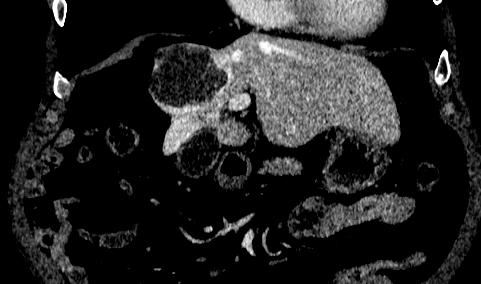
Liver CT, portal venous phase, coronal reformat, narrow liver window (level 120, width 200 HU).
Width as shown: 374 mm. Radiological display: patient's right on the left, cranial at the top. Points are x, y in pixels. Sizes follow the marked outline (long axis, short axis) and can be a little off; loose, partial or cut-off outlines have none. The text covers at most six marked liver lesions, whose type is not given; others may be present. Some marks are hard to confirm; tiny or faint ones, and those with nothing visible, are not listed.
Findings: Hypoattenuating, poorly enhancing lesion in the liver, subcapsular, about 6.0 x 4.8 cm. Its attenuation is about 40 HU; the adjacent liver is about 135 HU.
Summary: Hypoattenuating, poorly enhancing lesion in the liver, up to 6.0 cm here.